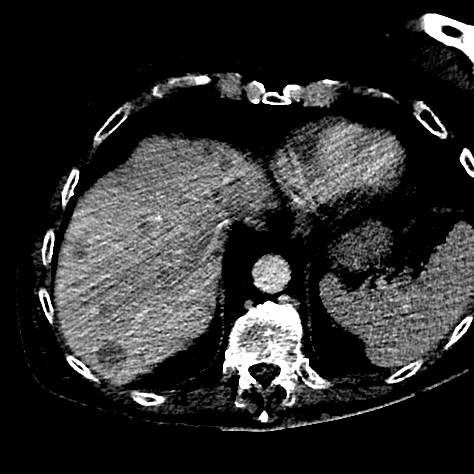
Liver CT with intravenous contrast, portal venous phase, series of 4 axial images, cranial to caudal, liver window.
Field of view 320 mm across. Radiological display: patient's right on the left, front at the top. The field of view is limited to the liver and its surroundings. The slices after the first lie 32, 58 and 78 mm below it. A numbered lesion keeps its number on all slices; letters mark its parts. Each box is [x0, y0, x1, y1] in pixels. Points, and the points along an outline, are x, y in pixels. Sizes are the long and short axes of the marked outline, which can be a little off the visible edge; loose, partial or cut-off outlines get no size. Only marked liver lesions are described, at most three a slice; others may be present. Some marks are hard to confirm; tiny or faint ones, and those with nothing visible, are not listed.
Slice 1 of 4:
This slice shows at least two marked liver lesions. (1) Hypoattenuating lesion, 2.1 x 2.0 cm, in the right lobe, toward the back, within [97, 341, 125, 371]. (2) Round hypoattenuating lesion in the right lobe, at (78, 248). This slice passes near its upper end. Lesion 1's attenuation is about 80 HU; the adjacent liver is about 115 HU.
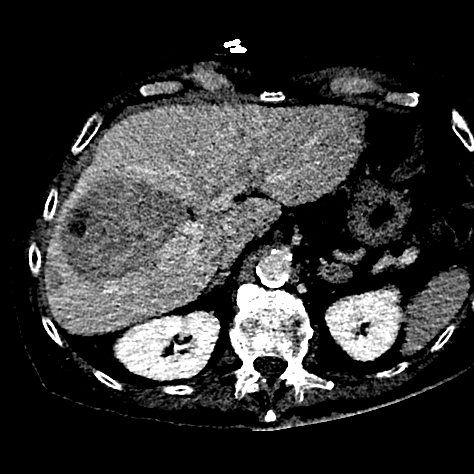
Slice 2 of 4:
Two marked liver lesions are seen on this slice. (2) 8.9 x 7.2 cm hypoattenuating lesion in the right liver lobe, within [60, 176, 186, 281]. (3) Hypoattenuating lesion, 1.0 x 0.9 cm, in the right hepatic lobe, within [49, 273, 62, 288]. Lesion 2 measures about 95 HU against about 125 HU in the liver around it.
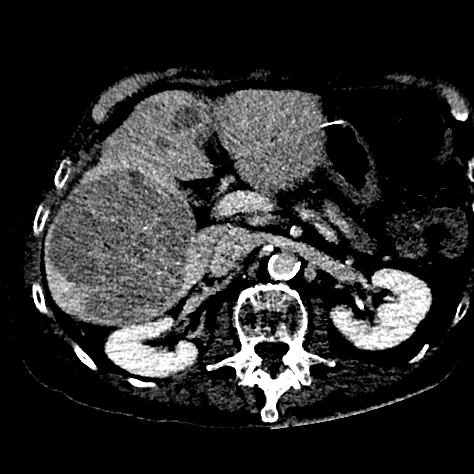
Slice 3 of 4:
Three focal liver lesions are marked on this slice. (2) 10.2 x 9.2 cm rounded hypoattenuating mass lesion mainly in the right lobe, within [48, 171, 189, 320]. (4) Hypoattenuating lesion, 2.0 x 1.6 cm, in the liver, within [173, 106, 199, 130]. (5) 0.9 x 0.7 cm hypoattenuating focal lesion in the liver, within [156, 138, 168, 148]. Lesion 2's attenuation is about 95 HU; the adjacent liver is about 125 HU.
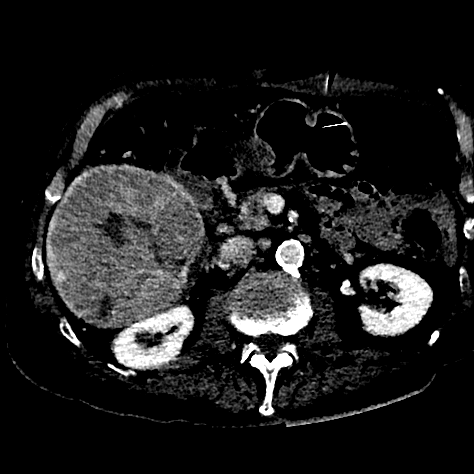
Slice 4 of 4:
(2) There is a lesion mostly in the right hepatic lobe, subcapsular, measuring about 11.4 x 10.4 cm. Its bounding box is [51, 165, 203, 331].
Impression: These slices show five marked liver lesions. The largest is 10.5 x 11.4 x 13.0 cm in extent (transverse x anteroposterior x craniocaudal), about 620 mL.